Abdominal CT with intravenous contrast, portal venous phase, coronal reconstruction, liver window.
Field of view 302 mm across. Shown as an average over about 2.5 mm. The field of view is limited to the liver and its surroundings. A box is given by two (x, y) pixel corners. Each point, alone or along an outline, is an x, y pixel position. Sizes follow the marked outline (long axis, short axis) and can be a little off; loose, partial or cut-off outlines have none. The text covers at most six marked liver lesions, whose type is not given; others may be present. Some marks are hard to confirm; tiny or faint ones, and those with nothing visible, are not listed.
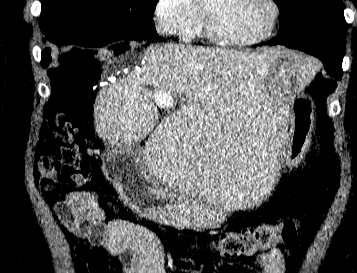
Description: A slightly hypoattenuating lesion is seen in the liver; it measures about 37 x 28 mm on this plane. It is hypoattenuating to the liver parenchyma by about 15 HU (70 versus 85 HU). Its edge follows (280, 56) (287, 56) (294, 60) (293, 70) (296, 73) (298, 88) (293, 95) (289, 98) (275, 97) (271, 95) (265, 84) (265, 79) (270, 72) (271, 66) (274, 61).
Conclusion: Slightly hypoattenuating lesion in the liver, up to 3.7 cm here.